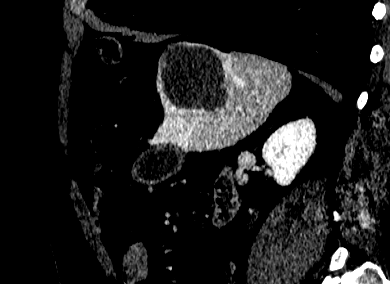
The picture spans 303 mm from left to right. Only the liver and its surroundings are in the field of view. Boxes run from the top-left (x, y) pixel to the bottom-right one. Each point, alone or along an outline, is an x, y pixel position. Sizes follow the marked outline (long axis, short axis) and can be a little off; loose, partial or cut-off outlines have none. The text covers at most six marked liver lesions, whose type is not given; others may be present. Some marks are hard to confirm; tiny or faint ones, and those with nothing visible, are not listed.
CT abdomen with intravenous contrast, portal venous phase, sagittal reformatted image, narrow liver window (level 120, width 200 HU).
This plane shows a hypoattenuating, poorly enhancing lesion in the liver, subcapsular, about 62 x 52 mm. It is hypoattenuating to the liver parenchyma by about 95 HU (40 versus 135 HU). Outline: 179,44 203,46 204,48 214,51 218,55 224,76 223,84 226,91 226,98 222,106 217,108 215,111 211,112 204,110 203,108 185,108 175,106 165,94 161,79 163,57 167,49 173,45.